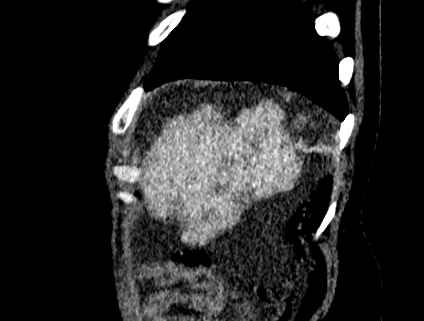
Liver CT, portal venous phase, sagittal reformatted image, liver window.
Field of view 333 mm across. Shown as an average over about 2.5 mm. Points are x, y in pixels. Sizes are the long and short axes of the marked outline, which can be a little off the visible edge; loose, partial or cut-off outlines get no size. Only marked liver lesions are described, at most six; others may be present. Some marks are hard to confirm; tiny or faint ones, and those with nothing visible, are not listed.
This plane shows a hypoattenuating lesion in the right hepatic lobe. It is hypoattenuating to the liver parenchyma by about 20 HU (65 versus 85 HU). Location on the image: (240, 193).